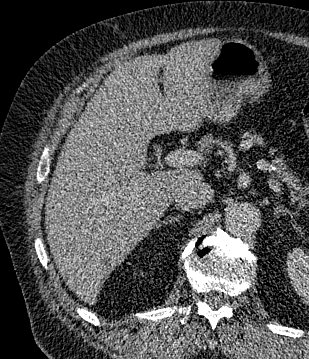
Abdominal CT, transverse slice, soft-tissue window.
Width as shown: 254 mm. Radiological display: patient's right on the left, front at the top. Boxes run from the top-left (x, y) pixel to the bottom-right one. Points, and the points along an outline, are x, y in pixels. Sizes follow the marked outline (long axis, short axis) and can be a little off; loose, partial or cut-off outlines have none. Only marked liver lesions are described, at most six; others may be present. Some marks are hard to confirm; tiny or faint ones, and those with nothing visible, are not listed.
Hypoattenuating focal lesion in the right liver lobe, posteriorly, about 7 mm. At this size it is too small to characterize. Its bounding box is (103, 259) to (110, 266).